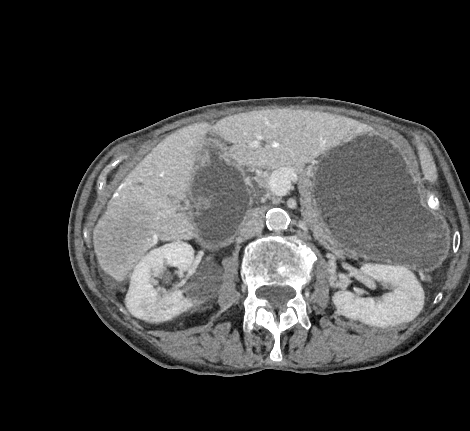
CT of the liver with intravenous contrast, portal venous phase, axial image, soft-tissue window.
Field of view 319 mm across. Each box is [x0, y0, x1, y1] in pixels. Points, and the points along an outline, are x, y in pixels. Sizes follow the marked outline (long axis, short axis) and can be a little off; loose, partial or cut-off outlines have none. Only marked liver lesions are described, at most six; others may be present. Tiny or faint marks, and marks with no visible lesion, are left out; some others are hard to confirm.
FINDINGS: Hypoattenuating mass lesion in the right hepatic lobe. It is hypoattenuating to the liver parenchyma by about 20 HU (90 versus 110 HU). Location on the image: (130, 229).
Conclusion: Hypoattenuating mass lesion in the right hepatic lobe.